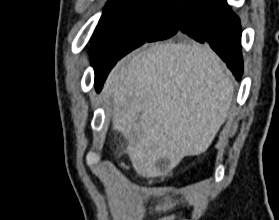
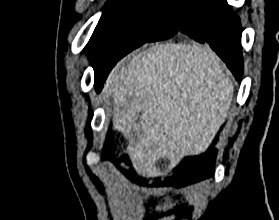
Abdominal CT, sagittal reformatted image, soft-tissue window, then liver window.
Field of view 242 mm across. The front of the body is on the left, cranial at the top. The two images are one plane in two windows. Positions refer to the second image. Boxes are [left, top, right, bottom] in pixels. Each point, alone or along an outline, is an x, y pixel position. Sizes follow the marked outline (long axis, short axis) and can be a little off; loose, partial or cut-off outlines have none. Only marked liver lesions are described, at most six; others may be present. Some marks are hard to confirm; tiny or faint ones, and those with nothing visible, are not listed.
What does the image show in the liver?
This plane shows three marked areas, which belong to two liver lesions. (1) 1.5 x 1.3 cm round hypoattenuating lesion in the right lobe, outline 160,157 166,157 169,159 169,165 167,170 165,171 158,171 156,169 155,161. (2a) Hypoattenuating part in the right lobe, at (136, 134). Only its margin lies in this plane. (2b) Hypoattenuating part in the right liver lobe, at (138, 120). This plane passes near its edge.
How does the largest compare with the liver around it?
Lesion 1 is hypoattenuating to the liver parenchyma by about 60 HU (25 versus 85 HU). It is well circumscribed.